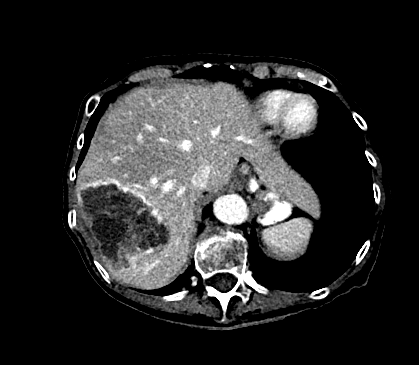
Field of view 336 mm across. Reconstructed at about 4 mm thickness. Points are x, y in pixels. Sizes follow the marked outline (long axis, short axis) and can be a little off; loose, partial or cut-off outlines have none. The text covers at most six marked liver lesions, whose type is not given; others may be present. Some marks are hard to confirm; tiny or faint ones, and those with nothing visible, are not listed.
CT of the upper abdomen, transverse slice, liver window, W 200 L 110.
Description: This slice shows a hypoattenuating lesion in the right liver lobe, about 8.0 x 5.9 cm. It is hypoattenuating to the liver parenchyma by about 85 HU (50 versus 135 HU). Its attenuation is heterogeneous, from about 25 to 95 HU.
IMPRESSION: Hypoattenuating lesion in the right liver lobe, 8.0 cm on this slice.